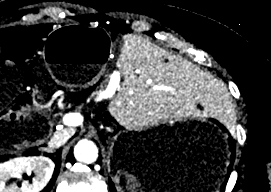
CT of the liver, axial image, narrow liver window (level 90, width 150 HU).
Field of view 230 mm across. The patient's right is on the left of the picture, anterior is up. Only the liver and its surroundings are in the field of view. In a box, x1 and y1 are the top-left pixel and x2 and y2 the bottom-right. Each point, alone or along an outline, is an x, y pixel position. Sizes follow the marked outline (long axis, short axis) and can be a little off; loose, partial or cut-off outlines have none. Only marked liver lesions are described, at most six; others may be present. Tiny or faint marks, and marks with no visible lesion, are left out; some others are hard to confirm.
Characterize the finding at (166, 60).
Hypoattenuating focal lesion in the liver, about 0.4 cm. At this size it is too small to characterize.
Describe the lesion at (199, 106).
Hypoattenuating lesion in the liver, about 0.7 x 0.5 cm.